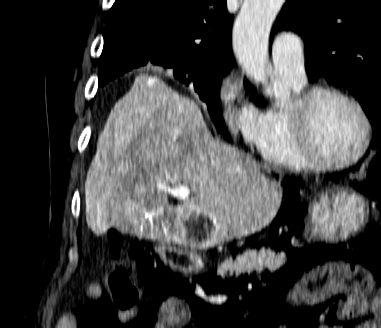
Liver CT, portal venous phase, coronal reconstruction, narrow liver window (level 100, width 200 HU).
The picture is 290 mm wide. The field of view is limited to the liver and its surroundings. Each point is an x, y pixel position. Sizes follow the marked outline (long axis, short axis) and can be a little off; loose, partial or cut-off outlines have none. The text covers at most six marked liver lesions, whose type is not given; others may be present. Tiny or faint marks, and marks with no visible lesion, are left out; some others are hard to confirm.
This plane shows three marked liver lesions. (1) Large hypoattenuating mass lesion, mainly in the right lobe, at (167, 138). (2) 25 x 23 mm round poorly enhancing, hypoattenuating lesion in the liver, at (198, 227). (3) Hyperattenuating focal lesion in the right liver lobe, at (149, 81). Only its margin lies in this plane. Lesion 1 is hypoattenuating to the liver parenchyma by about 20 HU (105 versus 125 HU). It may consist of adjoining lesions.